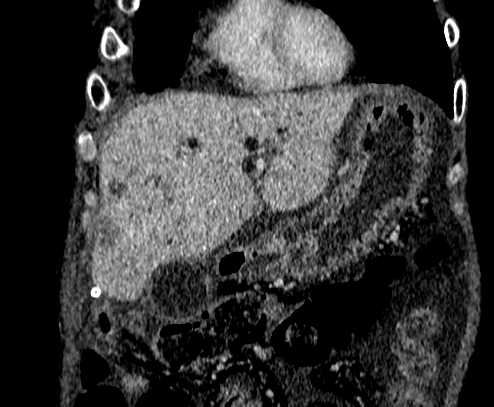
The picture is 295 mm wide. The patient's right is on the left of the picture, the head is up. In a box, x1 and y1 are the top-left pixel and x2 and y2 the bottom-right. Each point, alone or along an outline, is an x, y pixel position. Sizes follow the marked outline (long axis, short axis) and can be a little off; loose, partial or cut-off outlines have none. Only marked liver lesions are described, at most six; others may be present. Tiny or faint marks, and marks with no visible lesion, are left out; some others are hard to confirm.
Liver CT with intravenous contrast, portal venous phase, coronal reconstruction, liver window, W 200 L 90.
- Findings: This plane shows two marked liver lesions. (1) 15 by 13 mm round hypoattenuating lesion in the right lobe, outline 107,224 115,226 119,231 119,238 112,247 103,247 98,240 100,229. (2) Poorly enhancing, hypoattenuating lesion, 12 by 9 mm, in the right liver lobe, outline 110,181 124,182 126,190 123,195 114,195 108,190.
- Appearance: Lesion 1's attenuation is about 70 HU; the adjacent liver is about 100 HU.
- Impression: Two liver lesions in the right lobe, the largest 1.5 cm on this plane.